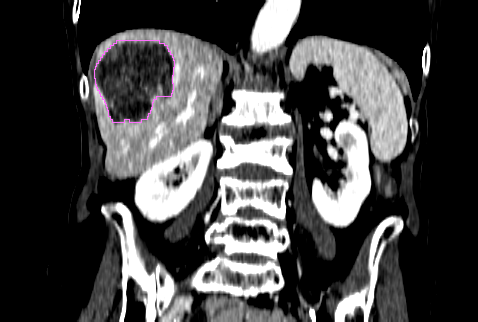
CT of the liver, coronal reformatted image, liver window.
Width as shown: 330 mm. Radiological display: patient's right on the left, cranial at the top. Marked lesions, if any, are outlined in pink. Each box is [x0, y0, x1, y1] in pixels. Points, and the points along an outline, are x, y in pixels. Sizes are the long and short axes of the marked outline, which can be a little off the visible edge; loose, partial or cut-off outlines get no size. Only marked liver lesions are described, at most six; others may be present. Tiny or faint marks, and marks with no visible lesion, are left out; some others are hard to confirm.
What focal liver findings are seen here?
A hypoattenuating lesion is seen in the right lobe; it measures about 63 x 54 mm on this plane.
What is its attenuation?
It is hypoattenuating to the liver parenchyma by about 90 HU (55 versus 145 HU). It is heterogeneous, ranging from about 30 to 85 HU. It is well circumscribed.